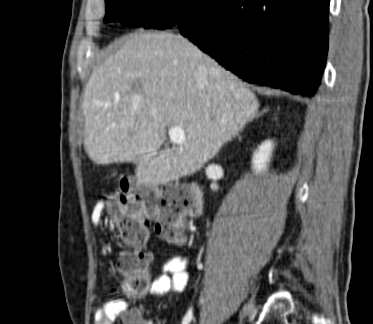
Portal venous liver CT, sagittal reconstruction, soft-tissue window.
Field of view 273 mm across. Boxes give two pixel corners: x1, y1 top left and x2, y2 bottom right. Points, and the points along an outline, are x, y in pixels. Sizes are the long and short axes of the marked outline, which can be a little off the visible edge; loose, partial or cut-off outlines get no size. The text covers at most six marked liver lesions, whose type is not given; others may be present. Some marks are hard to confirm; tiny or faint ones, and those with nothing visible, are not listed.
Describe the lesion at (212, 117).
Hypoattenuating focal lesion in the liver, about 4 mm. It is too small to characterize.
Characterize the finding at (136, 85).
Round hypoattenuating focal lesion in the liver, about 10 x 8 mm. It measures about 65 HU against about 105 HU in the liver around it.